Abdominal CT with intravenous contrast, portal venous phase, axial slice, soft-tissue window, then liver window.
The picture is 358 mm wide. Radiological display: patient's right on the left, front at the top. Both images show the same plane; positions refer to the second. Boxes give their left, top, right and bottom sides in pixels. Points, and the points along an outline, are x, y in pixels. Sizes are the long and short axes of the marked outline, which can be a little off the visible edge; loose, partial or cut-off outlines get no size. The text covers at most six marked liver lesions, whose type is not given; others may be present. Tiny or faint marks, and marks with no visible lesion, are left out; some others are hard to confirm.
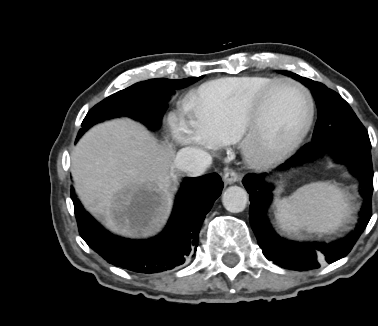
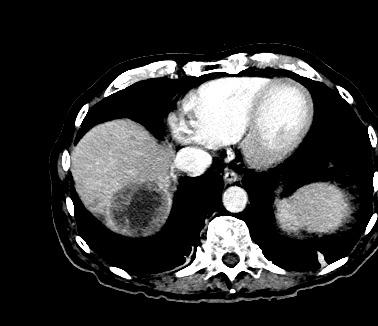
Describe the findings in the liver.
There is a rounded poorly enhancing, hypoattenuating lesion in the right lobe, toward the back, measuring about 5.6 x 5.1 cm.
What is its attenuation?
It is hypoattenuating to the liver parenchyma by about 55 HU (45 versus 100 HU).
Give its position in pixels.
Its outline runs through (145, 181) (154, 181) (159, 185) (166, 197) (166, 209) (160, 223) (154, 230) (141, 234) (134, 234) (126, 229) (118, 227) (115, 224) (110, 214) (110, 207) (114, 195) (124, 186) (132, 183) (141, 183).